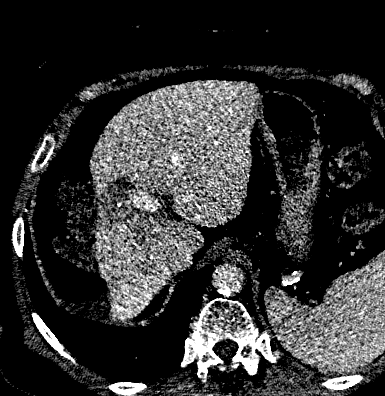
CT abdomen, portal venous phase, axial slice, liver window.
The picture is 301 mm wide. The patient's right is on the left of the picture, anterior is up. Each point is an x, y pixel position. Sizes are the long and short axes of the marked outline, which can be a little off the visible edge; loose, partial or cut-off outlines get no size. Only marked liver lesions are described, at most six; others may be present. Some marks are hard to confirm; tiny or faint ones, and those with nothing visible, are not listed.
FINDINGS: Hypoattenuating lesion in the liver. It measures about 65 HU against about 100 HU in the liver around it. It enhances only in part, measuring from about 25 to 110 HU. Position: (115, 202).
IMPRESSION: Hypoattenuating lesion in the liver on this slice.